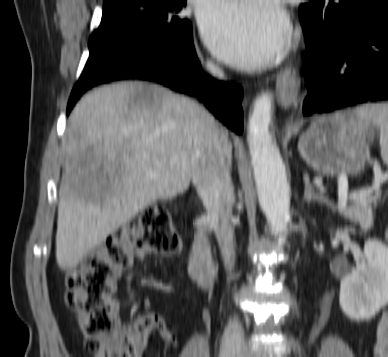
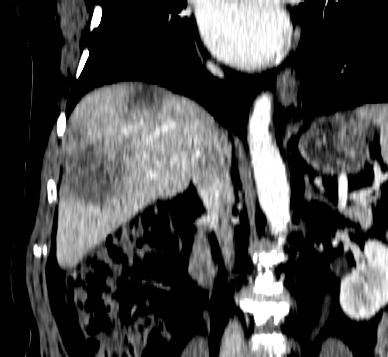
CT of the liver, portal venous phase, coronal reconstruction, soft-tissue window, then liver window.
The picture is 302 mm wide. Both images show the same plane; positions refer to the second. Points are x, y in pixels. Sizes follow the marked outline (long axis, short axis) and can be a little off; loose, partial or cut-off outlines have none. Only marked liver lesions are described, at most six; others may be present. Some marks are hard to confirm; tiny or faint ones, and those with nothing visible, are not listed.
On this image: Two marked liver lesions are seen on this plane. (1) 67 by 50 mm hypoattenuating, poorly enhancing lesion in the right lobe, at (94, 174). (2) 33 by 28 mm hypoattenuating, poorly enhancing mass lesion in the right hepatic lobe, abutting the liver capsule, at (139, 96). Lesion 1 is hypoattenuating to the liver parenchyma by about 35 HU (55 versus 90 HU).
Conclusion: Multiple liver lesions in the right lobe, up to 6.7 cm here.